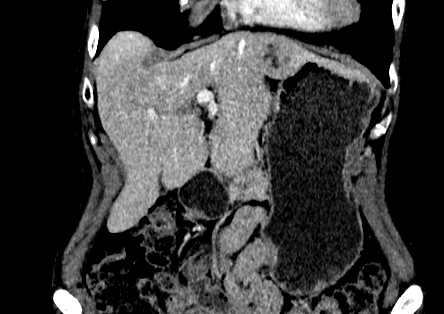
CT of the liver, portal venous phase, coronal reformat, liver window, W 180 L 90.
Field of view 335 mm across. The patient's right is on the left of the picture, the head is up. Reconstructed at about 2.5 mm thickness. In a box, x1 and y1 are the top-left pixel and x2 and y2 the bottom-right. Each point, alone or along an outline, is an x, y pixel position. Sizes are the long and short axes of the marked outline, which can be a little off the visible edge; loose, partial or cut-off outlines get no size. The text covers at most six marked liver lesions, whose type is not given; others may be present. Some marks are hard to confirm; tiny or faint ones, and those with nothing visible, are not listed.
Findings: Hypoattenuating lesion in the left hepatic lobe. It measures about 80 HU against about 100 HU in the liver around it. It lies at (279, 54).
Conclusion: Hypoattenuating lesion in the left hepatic lobe on this plane.